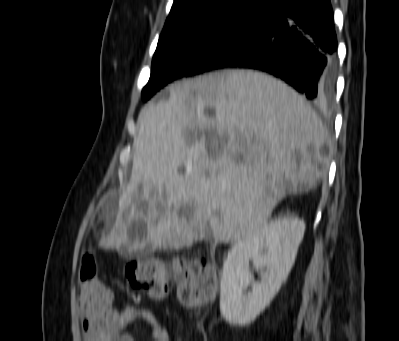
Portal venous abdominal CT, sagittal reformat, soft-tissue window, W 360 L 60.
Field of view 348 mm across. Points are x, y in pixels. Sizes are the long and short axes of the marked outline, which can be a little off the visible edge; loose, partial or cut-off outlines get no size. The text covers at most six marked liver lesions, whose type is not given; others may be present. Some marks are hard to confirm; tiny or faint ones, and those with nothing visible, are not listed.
There are seven marked areas on this plane; they are parts of three liver lesions. (1a) Large hypoattenuating part, in the liver, at (148, 204). (1b) Large hypoattenuating part, in the right hepatic lobe, at (211, 142). (1c) Large hypoattenuating part in the right hepatic lobe, at (302, 158). (2) Hypoattenuating focal lesion, 1.8 x 1.0 cm, in the liver, at (164, 95). (1d) 1.3 x 1.0 cm hypoattenuating part in the right lobe, posteriorly, at (323, 150). (1e) Hypoattenuating part, 0.8 cm, in the right liver lobe, at (206, 173). Part 1a's attenuation is about 50 HU; the adjacent liver is about 80 HU. It is partially enhancing, ranging from about 10 to 75 HU. Its outline is notched, as when neighboring lesions touch.